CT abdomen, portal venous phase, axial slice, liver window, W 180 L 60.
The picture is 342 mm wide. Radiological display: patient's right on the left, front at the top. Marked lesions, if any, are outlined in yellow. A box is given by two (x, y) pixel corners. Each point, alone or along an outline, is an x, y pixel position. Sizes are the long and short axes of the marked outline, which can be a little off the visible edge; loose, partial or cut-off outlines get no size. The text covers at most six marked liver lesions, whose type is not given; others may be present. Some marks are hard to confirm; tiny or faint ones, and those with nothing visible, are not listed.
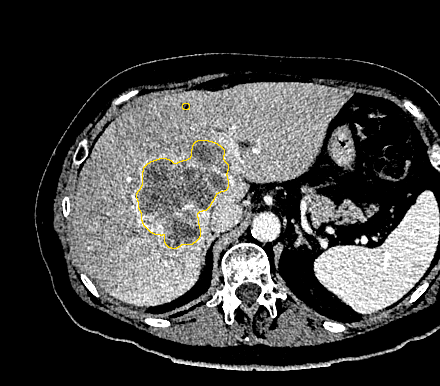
On this image: Two marked liver lesions are seen on this slice. (1) Hypoattenuating mass lesion in the liver, 88 by 59 mm overall, at (172, 194). (2) 5 mm hypoattenuating lesion in the liver, at (185, 106). At this size, lesion 2 is too small to characterize. Lesion 1's attenuation is about 55 HU; the adjacent liver is about 85 HU. It enhances only in part, measuring from about 25 to 100 HU. It could be a cluster of lesions or two adjacent lesions that have merged.
Conclusion: Two liver lesions, the largest 8.8 cm on this slice.